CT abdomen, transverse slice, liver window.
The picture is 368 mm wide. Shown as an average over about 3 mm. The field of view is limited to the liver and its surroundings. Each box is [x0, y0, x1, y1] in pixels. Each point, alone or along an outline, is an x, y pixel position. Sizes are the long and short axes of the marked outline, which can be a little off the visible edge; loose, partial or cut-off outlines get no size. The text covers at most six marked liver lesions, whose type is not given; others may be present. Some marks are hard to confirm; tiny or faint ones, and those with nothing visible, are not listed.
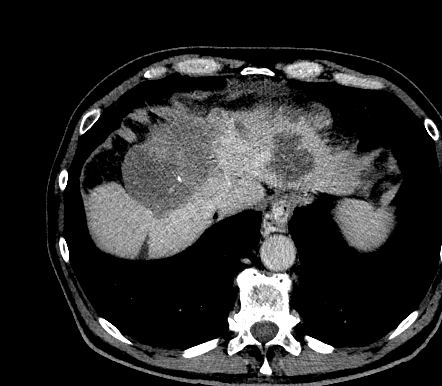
This slice shows at least four marked areas that join into one lesion outside it. (1a) 89 x 64 mm hypoattenuating part in the liver, outline 179,117 196,118 212,128 213,136 209,145 209,152 215,166 213,173 196,189 187,202 157,217 131,194 124,167 133,151 151,148 154,135. (1b) 46 x 39 mm hypoattenuating part in the left liver lobe, outline 289,129 298,133 301,136 302,144 313,155 314,167 312,171 300,180 294,182 282,183 278,181 275,176 266,169 265,166 271,154 273,136 277,133. (1c) Hypoattenuating part, in the left liver lobe, at (292, 115). (1d) Hypoattenuating part, in the left liver lobe, at (239, 124). Part 1a's attenuation is about 45 HU; the adjacent liver is about 85 HU.